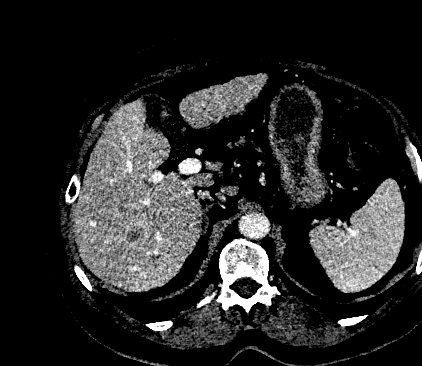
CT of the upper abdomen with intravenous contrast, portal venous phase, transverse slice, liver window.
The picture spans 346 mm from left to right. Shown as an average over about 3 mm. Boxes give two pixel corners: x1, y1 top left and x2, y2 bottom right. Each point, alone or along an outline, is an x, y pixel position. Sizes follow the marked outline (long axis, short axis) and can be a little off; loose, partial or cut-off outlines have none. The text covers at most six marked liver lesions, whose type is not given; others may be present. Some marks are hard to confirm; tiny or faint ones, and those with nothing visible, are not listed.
Findings: This slice shows a hypoattenuating focal lesion in the liver, about 14 x 11 mm. Its attenuation is about 75 HU; the adjacent liver is about 110 HU. Its outline runs through 132,227 138,227 142,230 142,235 135,240 130,240 127,237 127,233.
Impression: Hypoattenuating focal lesion in the liver, 1.4 cm on this slice.